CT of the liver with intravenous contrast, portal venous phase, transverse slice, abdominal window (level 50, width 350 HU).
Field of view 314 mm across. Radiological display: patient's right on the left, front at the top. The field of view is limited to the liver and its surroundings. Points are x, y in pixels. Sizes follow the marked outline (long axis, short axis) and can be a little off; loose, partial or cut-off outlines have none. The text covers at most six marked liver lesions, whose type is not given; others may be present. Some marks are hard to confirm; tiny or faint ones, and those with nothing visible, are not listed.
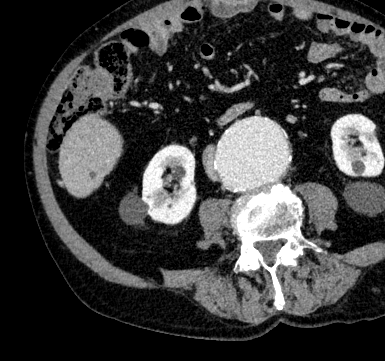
Findings: Hypoattenuating focal lesion in the right liver lobe, about 0.6 cm. It is too small to characterize. Location on the image: (92, 174).
Summary: Hypoattenuating focal lesion, 6 mm, in the right liver lobe.